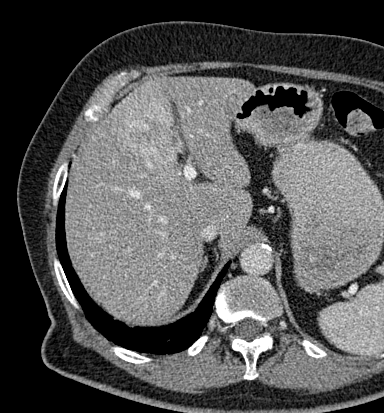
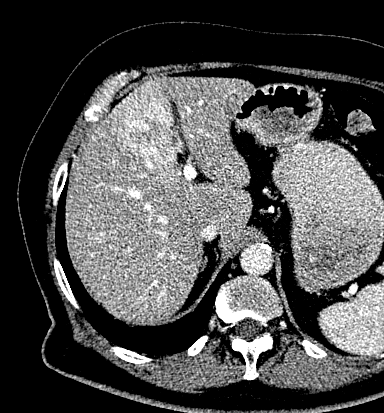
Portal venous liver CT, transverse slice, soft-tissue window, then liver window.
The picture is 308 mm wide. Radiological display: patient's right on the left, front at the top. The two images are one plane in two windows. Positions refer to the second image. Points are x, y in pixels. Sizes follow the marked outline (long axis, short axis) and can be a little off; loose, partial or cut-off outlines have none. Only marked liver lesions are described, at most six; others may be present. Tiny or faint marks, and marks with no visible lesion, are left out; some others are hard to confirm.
A faintly hyperattenuating lesion is seen in the liver. It measures about 105 HU against about 95 HU in the liver around it. Location on the image: (147, 135).